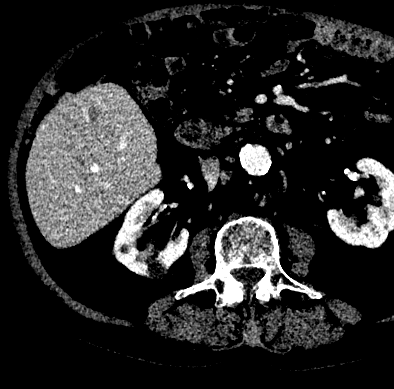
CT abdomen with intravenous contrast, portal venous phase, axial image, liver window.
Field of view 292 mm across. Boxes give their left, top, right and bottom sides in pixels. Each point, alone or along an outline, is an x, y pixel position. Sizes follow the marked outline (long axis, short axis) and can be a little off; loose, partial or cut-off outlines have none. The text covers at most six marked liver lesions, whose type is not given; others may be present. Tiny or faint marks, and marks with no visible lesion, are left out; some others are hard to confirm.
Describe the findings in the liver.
Rounded hypoattenuating lesion in the right liver lobe, toward the front, about 10 x 8 mm.
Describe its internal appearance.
It is hypoattenuating to the liver parenchyma by about 35 HU (70 versus 105 HU).
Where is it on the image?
Its bounding box is left=89, top=108, right=99, bottom=120.